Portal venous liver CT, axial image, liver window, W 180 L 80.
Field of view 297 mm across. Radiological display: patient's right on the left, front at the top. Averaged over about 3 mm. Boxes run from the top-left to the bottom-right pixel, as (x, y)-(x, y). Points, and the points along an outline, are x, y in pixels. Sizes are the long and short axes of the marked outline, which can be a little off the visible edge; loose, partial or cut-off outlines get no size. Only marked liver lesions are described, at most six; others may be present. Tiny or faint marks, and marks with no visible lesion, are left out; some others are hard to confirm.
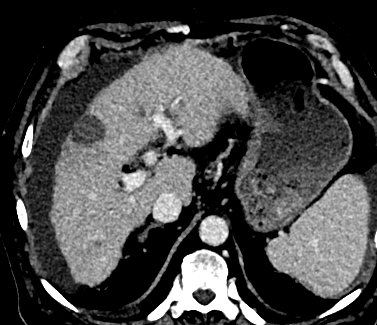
FINDINGS: At least two marked liver lesions are seen on this slice. (1) 29 x 26 mm round poorly enhancing, hypoattenuating focal lesion mainly in the right lobe, within (70, 114)-(105, 146). (2) Hypoattenuating focal lesion, 8 x 5 mm, in the liver, within (138, 107)-(144, 116). Lesion 1 measures about 40 HU against about 90 HU in the liver around it.
Conclusion: Multiple liver lesions, up to 2.9 cm here.